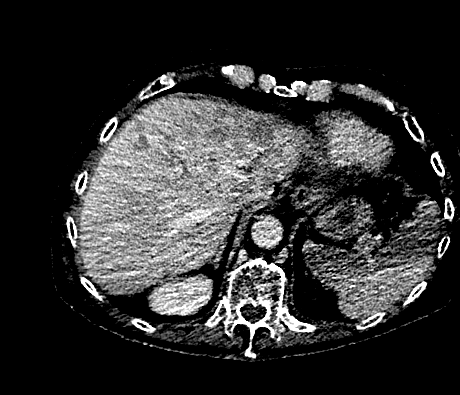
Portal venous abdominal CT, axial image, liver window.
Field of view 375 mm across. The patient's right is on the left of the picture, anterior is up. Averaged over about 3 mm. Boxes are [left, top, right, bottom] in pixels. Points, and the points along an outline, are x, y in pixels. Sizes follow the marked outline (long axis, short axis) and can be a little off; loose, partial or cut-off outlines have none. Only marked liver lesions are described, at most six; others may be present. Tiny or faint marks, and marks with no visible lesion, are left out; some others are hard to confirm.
{"findings": "At least three marked liver lesions are seen on this slice. (1) Large lobulated hypoattenuating mass in the left hepatic lobe, at (254, 135). (2) Hypoattenuating lesion in the liver, at (191, 130). (3) Hypoattenuating focal lesion in the right liver lobe, toward the front, at (143, 142).", "appearance": "Lesion 1's attenuation is about 85 HU; the adjacent liver is about 105 HU. Its outline is notched, as when neighboring lesions touch.", "impression": "Multiple liver lesions in both lobes. All are hypoattenuating to the liver."}